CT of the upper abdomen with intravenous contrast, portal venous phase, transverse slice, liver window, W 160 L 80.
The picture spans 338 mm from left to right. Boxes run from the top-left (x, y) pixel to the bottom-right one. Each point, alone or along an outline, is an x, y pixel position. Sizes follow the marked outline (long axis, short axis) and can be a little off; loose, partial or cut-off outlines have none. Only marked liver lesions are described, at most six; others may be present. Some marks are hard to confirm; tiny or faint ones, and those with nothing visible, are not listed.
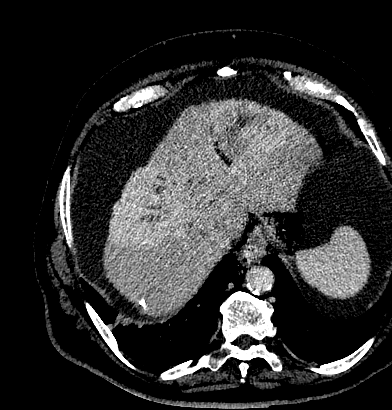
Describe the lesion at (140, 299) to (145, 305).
Markedly hyperattenuating focal lesion in the right hepatic lobe, toward the back, about 6 mm. At this size it is too small to characterize. It contains markedly hyperattenuating material (over 500 HU) at (142, 302).
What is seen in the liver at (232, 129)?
Slightly hypoattenuating lesion in the left hepatic lobe. It is hypoattenuating to the liver parenchyma by about 15 HU (75 versus 90 HU).
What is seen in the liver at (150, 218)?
Hypoattenuating lesion in the right hepatic lobe. This slice passes near its upper end.